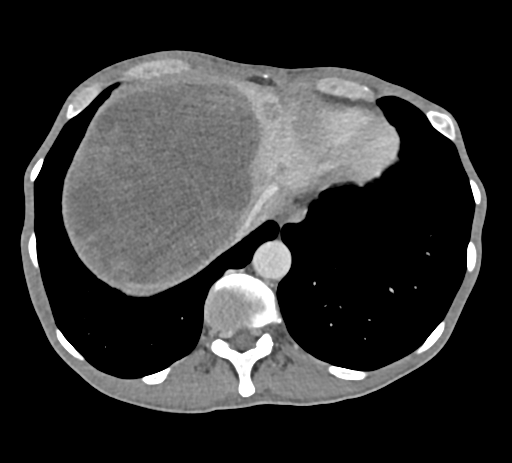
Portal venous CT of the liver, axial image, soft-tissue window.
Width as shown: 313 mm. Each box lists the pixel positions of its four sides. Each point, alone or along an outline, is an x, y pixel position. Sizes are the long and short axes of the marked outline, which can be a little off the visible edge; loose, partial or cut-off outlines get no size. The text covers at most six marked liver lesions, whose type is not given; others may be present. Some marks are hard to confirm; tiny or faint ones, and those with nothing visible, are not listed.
FINDINGS: There are four marked areas on this slice; they are parts of three liver lesions. (1a) 140 x 110 mm hypoattenuating, poorly enhancing part in the liver, abutting the liver capsule, within left=68, top=76, right=262, bottom=282. (2) Hypoattenuating lesion in the left lobe, at (308, 125). This slice passes near its upper end. (3) 12 x 11 mm hypoattenuating lesion in the left liver lobe, within left=262, top=102, right=279, bottom=119. (1b) Hypoattenuating part, 7 mm, in the left hepatic lobe, within left=276, top=165, right=285, bottom=175. Part 1a's attenuation is about 35 HU; the adjacent liver is about 110 HU.
Summary: Multiple liver lesions in both lobes, up to 14.0 cm here. All are hypoattenuating to the liver.